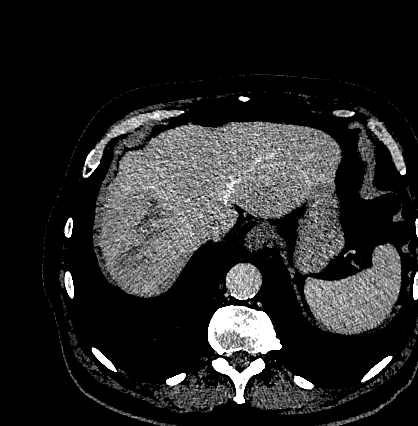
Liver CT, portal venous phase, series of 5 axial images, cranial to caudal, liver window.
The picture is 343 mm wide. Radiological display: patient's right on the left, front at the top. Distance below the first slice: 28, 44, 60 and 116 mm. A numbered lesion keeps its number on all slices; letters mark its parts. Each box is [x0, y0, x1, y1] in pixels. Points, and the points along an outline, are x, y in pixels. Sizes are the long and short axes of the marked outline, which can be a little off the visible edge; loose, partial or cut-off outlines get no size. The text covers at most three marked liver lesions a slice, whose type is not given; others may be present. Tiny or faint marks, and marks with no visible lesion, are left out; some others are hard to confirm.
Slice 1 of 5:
(1) A large almost isoattenuating mass lesion is seen mainly in the right lobe. It measures about 75 HU against about 80 HU in the liver around it. It lies at (139, 242).
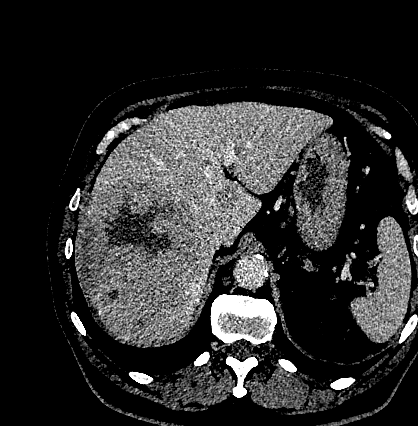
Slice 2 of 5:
This slice shows two marked liver lesions. (1) Lesion with heterogeneous contrast enhancement, 124 x 98 mm, mostly in the right hepatic lobe, within [80, 180, 199, 327]. (2) Rounded hypoattenuating lesion, 17 x 16 mm, in the left lobe, within [217, 187, 237, 206]. Lesion 1 is partially enhancing, ranging from about 15 to 95 HU.
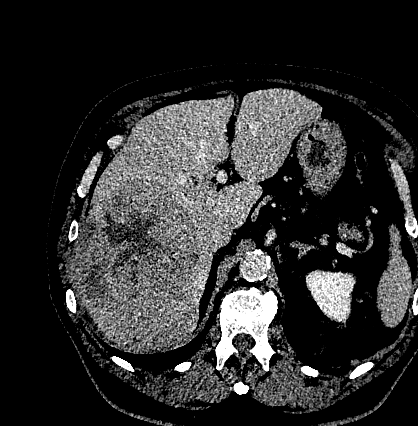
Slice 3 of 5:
(1) This slice shows a slightly hypoattenuating mass mainly in the right lobe, about 128 x 103 mm. Its attenuation is about 65 HU; the adjacent liver is about 80 HU. Position: [79, 180, 203, 334].
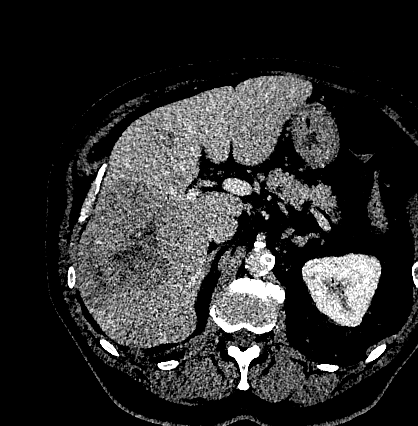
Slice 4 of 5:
(1) There is a large mildly hypoattenuating mass lesion mainly in the right lobe. It is hypoattenuating to the liver parenchyma by about 10 HU (70 versus 80 HU). Location on the image: (138, 267).
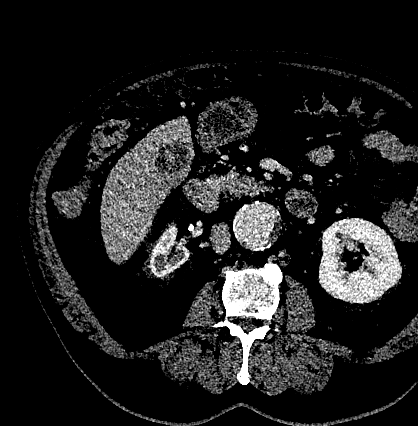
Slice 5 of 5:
(3) A round poorly enhancing, hypoattenuating lesion is seen in the liver; it measures about 32 x 27 mm on this slice. Its attenuation is about 35 HU; the adjacent liver is about 80 HU. Location on the image: [155, 141, 191, 174].
Impression: These slices show three marked liver lesions in both lobes.